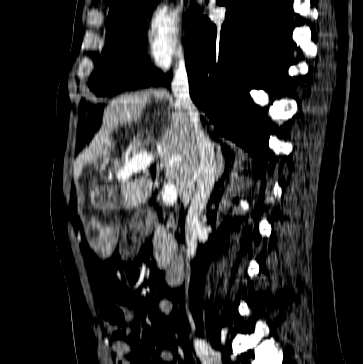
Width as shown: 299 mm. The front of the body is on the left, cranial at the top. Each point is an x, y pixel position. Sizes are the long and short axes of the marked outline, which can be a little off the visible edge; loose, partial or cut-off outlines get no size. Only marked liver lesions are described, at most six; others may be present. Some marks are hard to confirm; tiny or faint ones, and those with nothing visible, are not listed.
Portal venous liver CT, sagittal reformat, liver window, W 160 L 90.
There are three marked areas on this plane; they are parts of two liver lesions. (1) Lobulated poorly enhancing, hypoattenuating lesion in the liver, 74 x 28 mm overall, at (156, 116). (2a) Lobulated hypoattenuating, poorly enhancing part in the left lobe, at (103, 200). (2b) 8 mm hypoattenuating part in the left liver lobe, at (95, 234). Lesion 1 is hypoattenuating to the liver parenchyma by about 60 HU (45 versus 105 HU). It may consist of adjoining lesions.